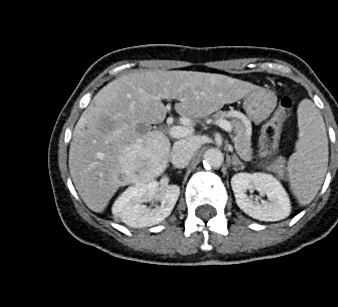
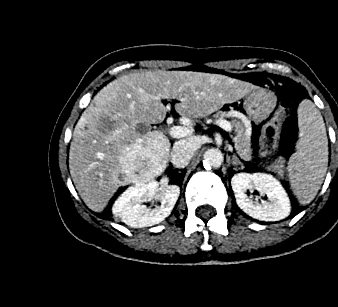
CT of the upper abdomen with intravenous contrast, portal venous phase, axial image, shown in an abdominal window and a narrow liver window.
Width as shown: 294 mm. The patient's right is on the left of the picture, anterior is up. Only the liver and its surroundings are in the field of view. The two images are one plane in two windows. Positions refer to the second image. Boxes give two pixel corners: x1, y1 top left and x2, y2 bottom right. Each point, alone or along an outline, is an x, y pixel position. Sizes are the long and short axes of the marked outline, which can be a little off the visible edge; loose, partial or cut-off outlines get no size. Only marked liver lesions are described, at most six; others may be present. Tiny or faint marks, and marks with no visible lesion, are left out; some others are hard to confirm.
Description: This slice shows three marked liver lesions. (1) Hyperattenuating mass, mostly in the right hepatic lobe, at (143, 163). (2) Round hypoattenuating lesion in the right hepatic lobe, at (107, 124). This slice passes near its lower end. (3) 11 x 10 mm poorly enhancing, hypoattenuating lesion in the right lobe, within x1=136 y1=123 x2=147 y2=134. Lesion 1's attenuation is about 130 HU; the adjacent liver is about 110 HU.
IMPRESSION: Multiple liver lesions in the right lobe.